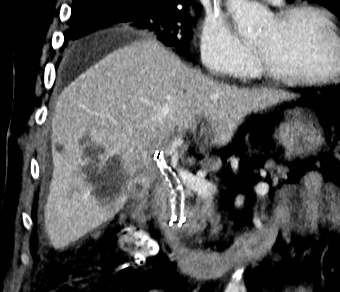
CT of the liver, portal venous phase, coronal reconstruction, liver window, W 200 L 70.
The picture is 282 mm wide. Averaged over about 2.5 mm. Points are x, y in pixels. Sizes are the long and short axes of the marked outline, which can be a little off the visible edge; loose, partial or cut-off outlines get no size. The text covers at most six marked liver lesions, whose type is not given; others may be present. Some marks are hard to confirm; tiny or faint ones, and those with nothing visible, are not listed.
This plane shows two marked liver lesions. (1) Large hypoattenuating lesion in the right liver lobe, at (108, 175). (2) 0.9 x 0.7 cm hypoattenuating focal lesion in the right hepatic lobe, at (59, 148). At this size, lesion 2 is too small to characterize. Lesion 1 is hypoattenuating to the liver parenchyma by about 50 HU (40 versus 90 HU). It is partially enhancing, ranging from about 25 to 80 HU. Its outline is notched, as when neighboring lesions touch.